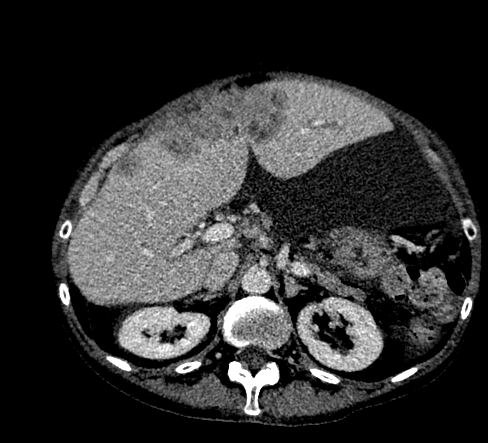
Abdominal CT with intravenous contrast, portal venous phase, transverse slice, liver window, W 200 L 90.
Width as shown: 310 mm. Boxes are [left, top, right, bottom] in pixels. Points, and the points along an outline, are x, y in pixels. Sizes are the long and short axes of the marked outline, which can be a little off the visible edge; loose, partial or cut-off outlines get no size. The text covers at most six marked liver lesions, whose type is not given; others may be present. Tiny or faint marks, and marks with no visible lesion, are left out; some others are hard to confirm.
On this image: Two focal liver lesions are marked on this slice. (1) Lobulated hypoattenuating lesion mostly in the left hepatic lobe, 84 x 32 mm overall, within [162, 89, 285, 159]. (2) 16 x 14 mm hypoattenuating lesion in the liver, within [117, 155, 140, 177]. Lesion 1's attenuation is about 75 HU; the adjacent liver is about 105 HU. Its outline is notched, as when neighboring lesions touch.
Conclusion: Multiple liver lesions, up to 8.4 cm here.